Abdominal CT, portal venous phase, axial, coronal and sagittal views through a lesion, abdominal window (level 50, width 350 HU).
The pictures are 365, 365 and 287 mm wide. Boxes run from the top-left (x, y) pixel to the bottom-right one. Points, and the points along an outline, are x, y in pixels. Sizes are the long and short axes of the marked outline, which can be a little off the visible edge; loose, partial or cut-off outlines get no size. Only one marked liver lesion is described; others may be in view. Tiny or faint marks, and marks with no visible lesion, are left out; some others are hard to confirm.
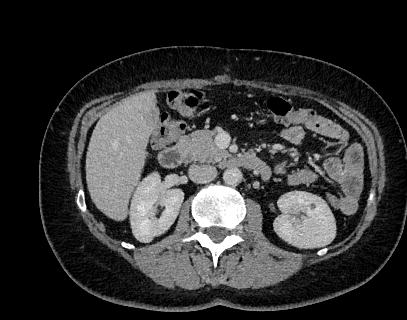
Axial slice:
This slice shows a hypoattenuating lesion in the liver, abutting the liver capsule, about 15 x 9 mm. Its attenuation is about 65 HU; the adjacent liver is about 90 HU. It lies within (147, 109) to (157, 124).
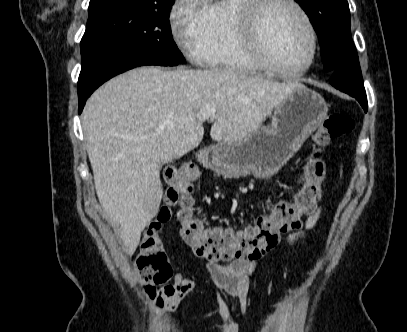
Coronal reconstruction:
Location on the image: (152, 207).
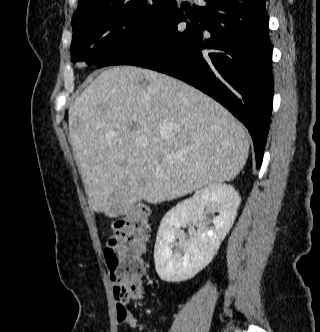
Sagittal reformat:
It lies at (115, 206).
Conclusion: Hypoattenuating lesion in the liver.